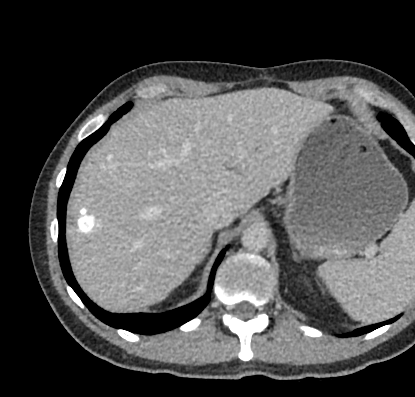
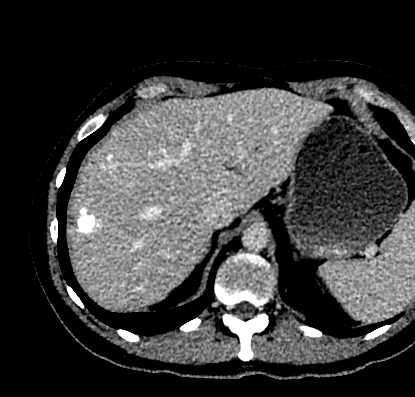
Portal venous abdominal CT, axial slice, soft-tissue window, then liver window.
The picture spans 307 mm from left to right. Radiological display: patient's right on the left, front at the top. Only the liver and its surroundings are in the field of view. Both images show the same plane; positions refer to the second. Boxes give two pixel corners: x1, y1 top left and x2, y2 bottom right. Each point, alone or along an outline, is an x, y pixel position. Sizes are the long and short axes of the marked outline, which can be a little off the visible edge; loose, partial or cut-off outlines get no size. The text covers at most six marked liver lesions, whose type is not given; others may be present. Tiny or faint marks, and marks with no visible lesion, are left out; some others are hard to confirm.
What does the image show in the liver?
A markedly hyperattenuating lesion is seen in the right lobe.
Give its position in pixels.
Location on the image: (86, 223).